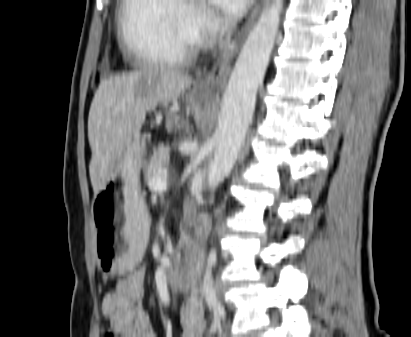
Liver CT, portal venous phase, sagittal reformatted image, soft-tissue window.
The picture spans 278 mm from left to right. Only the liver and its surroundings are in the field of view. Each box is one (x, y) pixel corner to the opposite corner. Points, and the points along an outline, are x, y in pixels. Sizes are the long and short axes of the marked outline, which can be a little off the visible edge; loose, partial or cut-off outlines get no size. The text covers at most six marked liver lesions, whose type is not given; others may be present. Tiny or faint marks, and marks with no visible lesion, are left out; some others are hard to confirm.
Description: There is a hypoattenuating lesion in the left lobe, measuring about 2.2 x 1.6 cm. It is hypoattenuating to the liver parenchyma by about 30 HU (80 versus 110 HU). Its edge follows 144,71 155,71 156,75 160,75 160,83 159,88 157,89 156,97 150,97 149,101 142,101 141,97 135,97 134,92 138,75 143,75.
Impression: Hypoattenuating lesion in the left lobe, up to 2.2 cm here.